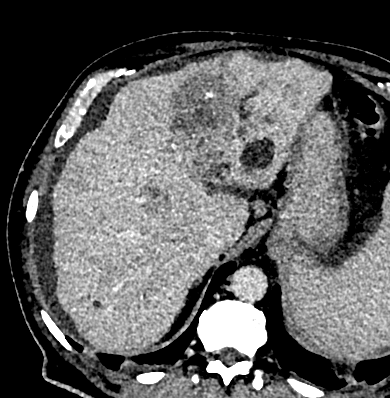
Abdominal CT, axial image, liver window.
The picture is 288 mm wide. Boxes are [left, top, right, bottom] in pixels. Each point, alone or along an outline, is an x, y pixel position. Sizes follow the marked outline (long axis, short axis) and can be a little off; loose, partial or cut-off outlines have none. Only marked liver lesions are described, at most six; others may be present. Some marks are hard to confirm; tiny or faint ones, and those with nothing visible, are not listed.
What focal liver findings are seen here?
Three focal liver lesions are marked on this slice. (1) Large hypoattenuating mass lesion in the left hepatic lobe, at (205, 110). (2) Hypoattenuating lesion, 2.7 x 2.2 cm, in the left hepatic lobe, within [241, 139, 273, 168]. (3) Hypoattenuating lesion, 0.6 cm, in the right hepatic lobe, toward the back, within [93, 301, 100, 307]. Lesion 3 is too small to characterize.
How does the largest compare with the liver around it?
Lesion 1's attenuation is about 60 HU; the adjacent liver is about 80 HU.